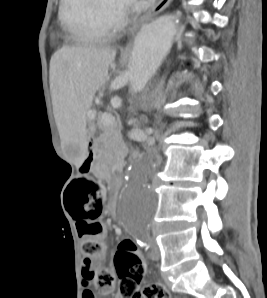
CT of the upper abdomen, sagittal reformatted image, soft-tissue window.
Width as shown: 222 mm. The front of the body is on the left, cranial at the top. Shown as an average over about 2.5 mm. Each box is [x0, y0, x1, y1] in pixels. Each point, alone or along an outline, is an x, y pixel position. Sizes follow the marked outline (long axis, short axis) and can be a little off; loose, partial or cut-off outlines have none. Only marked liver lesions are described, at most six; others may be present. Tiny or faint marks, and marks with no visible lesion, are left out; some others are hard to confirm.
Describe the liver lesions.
A rounded hypoattenuating focal lesion is seen in the left liver lobe; it measures about 15 by 13 mm on this plane.
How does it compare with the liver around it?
It is hypoattenuating to the liver parenchyma by about 35 HU (65 versus 100 HU).
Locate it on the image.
Its outline runs through 68,143 75,143 76,145 79,146 80,148 79,156 77,157 67,156 64,151 64,147.